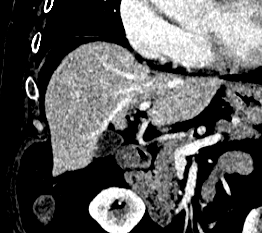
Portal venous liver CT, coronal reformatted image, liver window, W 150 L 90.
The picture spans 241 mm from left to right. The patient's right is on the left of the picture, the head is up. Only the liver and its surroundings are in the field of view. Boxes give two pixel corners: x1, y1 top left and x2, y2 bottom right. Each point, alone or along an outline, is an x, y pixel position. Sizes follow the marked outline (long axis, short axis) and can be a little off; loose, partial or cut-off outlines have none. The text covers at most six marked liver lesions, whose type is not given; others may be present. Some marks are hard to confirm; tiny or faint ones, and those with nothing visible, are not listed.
{"findings": "A hypoattenuating lesion is seen in the liver, subcapsular.", "position": "It lies at (153, 73).", "impression": "Hypoattenuating lesion in the liver on this plane."}